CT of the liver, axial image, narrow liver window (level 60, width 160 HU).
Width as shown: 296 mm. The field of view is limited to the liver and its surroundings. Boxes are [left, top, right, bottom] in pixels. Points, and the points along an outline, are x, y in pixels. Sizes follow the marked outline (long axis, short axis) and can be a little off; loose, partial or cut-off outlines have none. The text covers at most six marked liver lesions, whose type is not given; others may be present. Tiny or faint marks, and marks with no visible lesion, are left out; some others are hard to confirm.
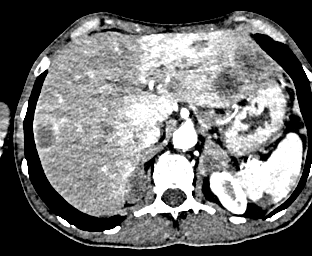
Findings: This slice shows at least five marked areas, which belong to at least three liver lesions. (1a) Large hypoattenuating part, in the left hepatic lobe, at (249, 67). (1b) Hypoattenuating part, mostly in the left hepatic lobe, at (173, 85). (2) Hypoattenuating focal lesion, 24 by 19 mm, in the right lobe, abutting the liver capsule, within [36, 124, 54, 147]. (3) Lesion, 17 by 11 mm, in the left hepatic lobe, within [191, 39, 207, 50]. (1c) Hypoattenuating part, in the left lobe, at (160, 71). Part 1a's attenuation is about 65 HU; the adjacent liver is about 100 HU. It is heterogeneous, ranging from about 30 to 105 HU.
IMPRESSION: Multiple liver lesions in both lobes.